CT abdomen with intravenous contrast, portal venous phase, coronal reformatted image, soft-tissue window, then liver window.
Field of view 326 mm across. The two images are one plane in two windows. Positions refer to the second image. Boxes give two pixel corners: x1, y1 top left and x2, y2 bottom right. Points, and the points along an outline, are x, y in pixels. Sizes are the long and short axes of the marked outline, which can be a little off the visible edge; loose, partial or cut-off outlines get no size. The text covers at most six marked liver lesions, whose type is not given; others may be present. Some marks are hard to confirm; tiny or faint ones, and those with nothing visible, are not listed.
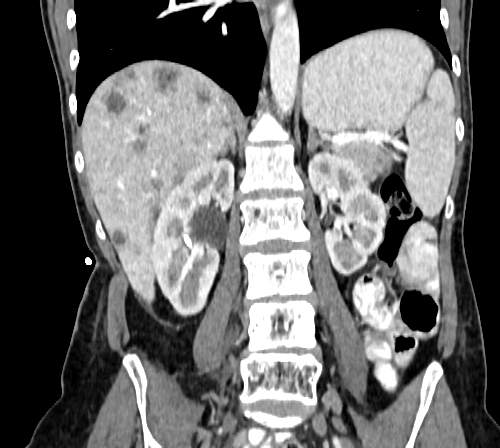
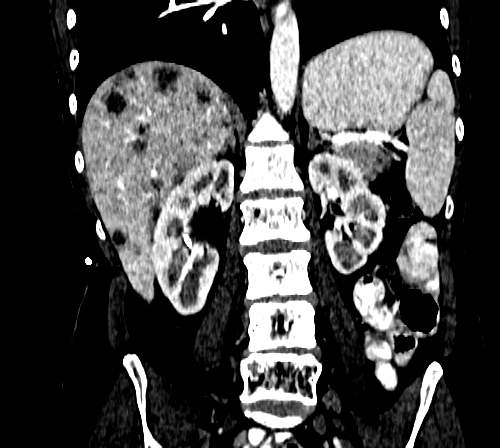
FINDINGS: This plane shows at least eight marked areas, which belong to at least seven liver lesions. (1) 20 x 18 mm round poorly enhancing, hypoattenuating focal lesion in the right lobe, abutting the liver capsule, within x1=153 y1=64 x2=180 y2=93. (2) Rounded hypoattenuating lesion, 16 x 14 mm, in the right lobe, within x1=104 y1=92 x2=126 y2=114. (3a) Hypoattenuating part, 20 x 10 mm, in the right lobe, within x1=132 y1=124 x2=147 y2=153. (4) 13 x 11 mm round hypoattenuating, poorly enhancing lesion in the liver, within x1=195 y1=87 x2=210 y2=105. (5) Hypoattenuating lesion, 11 x 9 mm, in the right lobe, within x1=111 y1=230 x2=126 y2=245. (6) Hypoattenuating focal lesion, in the right liver lobe, at (181, 172). Only its margin lies in this plane. Lesion 1's attenuation is about 55 HU; the adjacent liver is about 135 HU.
Summary: Multiple liver lesions. All are hypoattenuating to the liver.